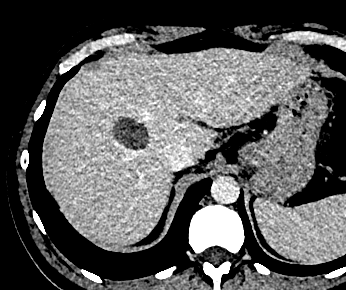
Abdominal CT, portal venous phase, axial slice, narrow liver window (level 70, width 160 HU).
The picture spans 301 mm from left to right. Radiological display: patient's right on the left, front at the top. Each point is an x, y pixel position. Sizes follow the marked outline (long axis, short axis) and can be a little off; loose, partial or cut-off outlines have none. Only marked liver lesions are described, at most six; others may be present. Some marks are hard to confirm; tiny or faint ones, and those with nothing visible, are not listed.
There is a hypoattenuating lesion mainly in the right lobe, measuring about 3.3 x 2.5 cm. Its attenuation is about 35 HU; the adjacent liver is about 105 HU. It is well defined.